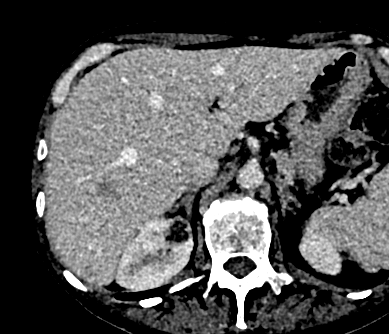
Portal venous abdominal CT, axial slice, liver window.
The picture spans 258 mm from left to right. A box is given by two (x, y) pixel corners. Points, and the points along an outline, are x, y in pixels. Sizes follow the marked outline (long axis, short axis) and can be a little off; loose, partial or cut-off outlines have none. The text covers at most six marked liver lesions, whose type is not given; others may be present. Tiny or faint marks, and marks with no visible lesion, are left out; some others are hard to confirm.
Hypoattenuating focal lesion in the right hepatic lobe, about 12 x 10 mm. It is hypoattenuating to the liver parenchyma by about 25 HU (70 versus 95 HU). Location on the image: (98, 181)-(114, 196).